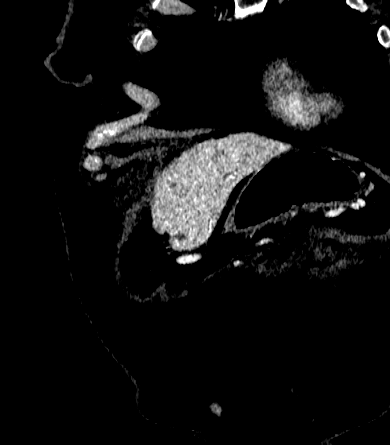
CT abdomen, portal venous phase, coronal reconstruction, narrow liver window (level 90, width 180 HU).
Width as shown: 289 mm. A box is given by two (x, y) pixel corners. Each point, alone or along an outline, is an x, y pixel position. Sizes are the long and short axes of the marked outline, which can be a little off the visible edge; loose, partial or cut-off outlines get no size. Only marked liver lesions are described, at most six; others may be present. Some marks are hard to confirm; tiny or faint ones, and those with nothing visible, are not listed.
Two focal liver lesions are marked on this plane. (1) Hypoattenuating lesion in the liver, at (175, 236). (2) Hypoattenuating lesion, 0.5 cm, in the liver, outline (170, 183) (175, 183) (173, 188) (170, 186). Lesion 2 is too small to characterize.